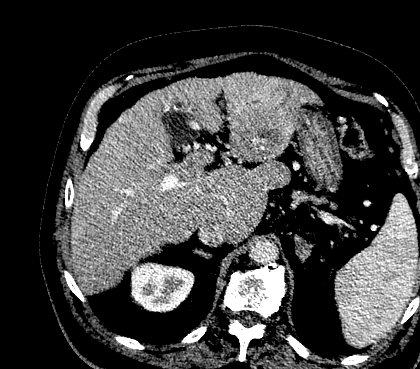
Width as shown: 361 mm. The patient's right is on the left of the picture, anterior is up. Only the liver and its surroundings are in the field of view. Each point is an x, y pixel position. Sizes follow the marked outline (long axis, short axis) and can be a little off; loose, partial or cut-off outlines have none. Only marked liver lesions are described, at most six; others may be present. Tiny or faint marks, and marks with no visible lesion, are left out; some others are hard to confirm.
CT of the liver, portal venous phase, axial image, liver window.
Findings: This slice shows a rounded mass lesion with heterogeneous contrast enhancement in the left lobe, about 42 by 38 mm.
Conclusion: Rounded mass lesion with heterogeneous contrast enhancement in the left lobe, 4.2 cm on this slice.